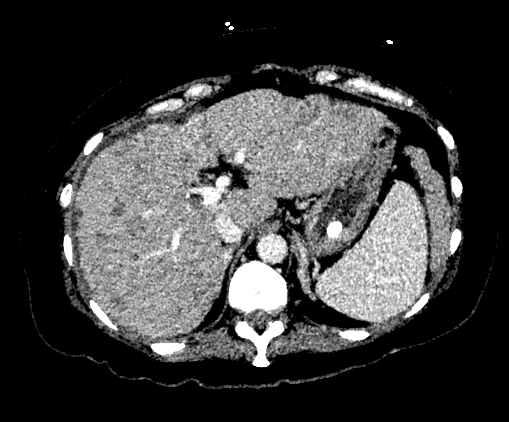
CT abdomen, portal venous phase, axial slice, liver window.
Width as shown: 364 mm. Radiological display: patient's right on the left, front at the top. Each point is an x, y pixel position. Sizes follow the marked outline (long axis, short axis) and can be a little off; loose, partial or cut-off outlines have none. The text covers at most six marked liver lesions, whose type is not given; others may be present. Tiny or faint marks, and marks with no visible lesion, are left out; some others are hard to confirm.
- Findings: This slice shows three marked liver lesions. (1) Hypoattenuating lesion, 6 mm, in the right liver lobe, posteriorly, at (116, 301). (2) Hypoattenuating focal lesion in the right hepatic lobe, at (116, 211). (3) Hypoattenuating lesion, 4 mm, in the right hepatic lobe, at (79, 213). At this size, lesions 1 and 3 are too small to characterize.
- Impression: Three liver lesions in the right lobe on this slice. All are hypoattenuating to the liver.